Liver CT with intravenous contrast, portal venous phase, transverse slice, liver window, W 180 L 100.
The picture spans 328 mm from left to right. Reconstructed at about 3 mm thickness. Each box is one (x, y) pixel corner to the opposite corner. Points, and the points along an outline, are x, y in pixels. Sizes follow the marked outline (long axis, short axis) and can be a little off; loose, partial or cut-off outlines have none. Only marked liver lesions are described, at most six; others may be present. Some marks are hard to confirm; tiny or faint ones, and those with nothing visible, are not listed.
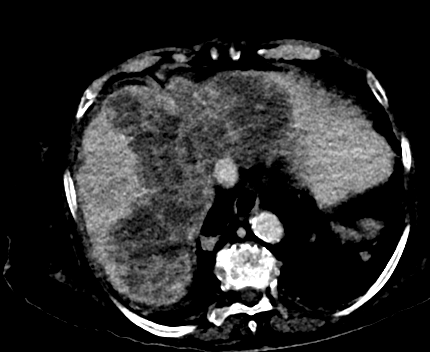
{"findings": "Hypoattenuating lesion in the liver, about 19.6 x 10.8 cm overall.", "appearance": "It is hypoattenuating to the liver parenchyma by about 50 HU (60 versus 110 HU). It enhances only in part, measuring from about 35 to 90 HU. It could be a cluster of lesions or two adjacent lesions that have merged.", "position": "(104, 72) to (292, 303).", "impression": "Hypoattenuating lesion, 19.6 cm, in the liver."}